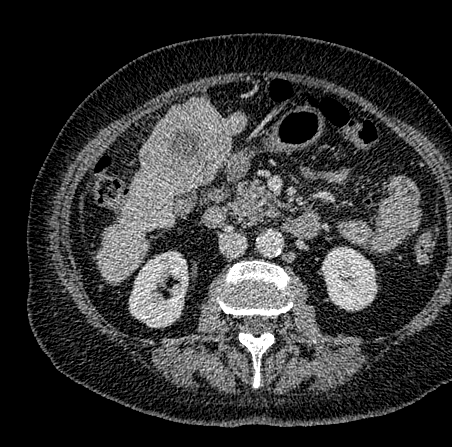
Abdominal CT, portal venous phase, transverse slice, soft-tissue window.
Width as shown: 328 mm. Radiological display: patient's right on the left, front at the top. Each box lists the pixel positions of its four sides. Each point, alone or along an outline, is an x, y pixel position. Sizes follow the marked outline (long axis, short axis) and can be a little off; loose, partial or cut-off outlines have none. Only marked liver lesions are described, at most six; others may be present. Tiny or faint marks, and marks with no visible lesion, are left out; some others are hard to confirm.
On this image: This slice shows a poorly enhancing, hypoattenuating mass lesion in the liver. It measures about 50 HU against about 80 HU in the liver around it. Position: (193, 151).
IMPRESSION: Poorly enhancing, hypoattenuating mass lesion in the liver.